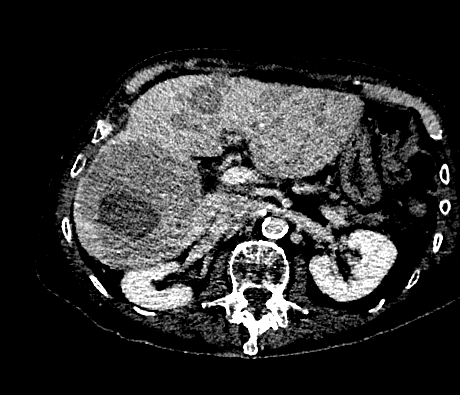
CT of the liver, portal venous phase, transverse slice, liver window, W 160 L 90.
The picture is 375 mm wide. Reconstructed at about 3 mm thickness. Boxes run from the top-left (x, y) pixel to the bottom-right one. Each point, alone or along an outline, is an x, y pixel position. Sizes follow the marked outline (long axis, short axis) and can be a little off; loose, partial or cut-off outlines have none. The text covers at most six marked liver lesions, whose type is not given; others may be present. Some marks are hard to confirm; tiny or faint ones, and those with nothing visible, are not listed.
This slice shows at least three marked liver lesions. (1) Hypoattenuating mass lesion, 101 by 96 mm, mostly in the right hepatic lobe, within (79, 141) to (196, 257). (2) Hypoattenuating lesion in the liver, 56 by 28 mm overall, within (171, 82) to (228, 129). (3) Hypoattenuating lesion in the left liver lobe, at (320, 121). It is larger on the slices below. Lesion 1's attenuation is about 80 HU; the adjacent liver is about 110 HU. It enhances unevenly, from about 40 to 110 HU.